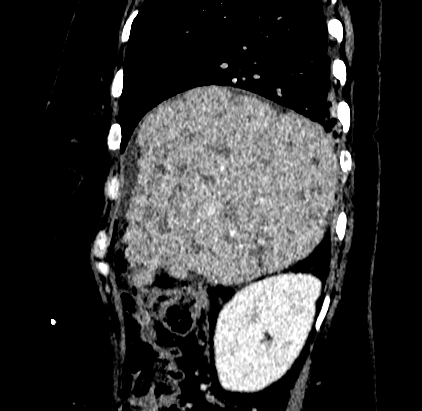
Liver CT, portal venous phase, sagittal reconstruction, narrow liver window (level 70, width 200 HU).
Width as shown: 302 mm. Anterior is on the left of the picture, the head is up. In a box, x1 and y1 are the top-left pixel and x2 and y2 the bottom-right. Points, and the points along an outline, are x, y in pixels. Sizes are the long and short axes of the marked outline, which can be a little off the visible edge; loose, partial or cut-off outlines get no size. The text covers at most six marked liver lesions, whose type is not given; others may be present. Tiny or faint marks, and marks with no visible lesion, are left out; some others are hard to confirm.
Six marked liver lesions are seen on this plane. (1) Hypoattenuating lesion, in the right hepatic lobe, at (260, 246). (2) Hypoattenuating lesion in the right liver lobe, anteriorly, at (160, 170). (3) Hypoattenuating lesion, 0.7 cm, in the right lobe, posteriorly, within x1=310 y1=157 x2=319 y2=165. (4) Hypoattenuating lesion in the right liver lobe, toward the back, at (317, 190). (5) Hypoattenuating lesion in the right hepatic lobe, at (205, 177). (6) Hypoattenuating lesion in the right liver lobe, posteriorly, at (289, 145). Lesion 3 is too small to characterize. Lesion 1's attenuation is about 65 HU; the adjacent liver is about 95 HU.